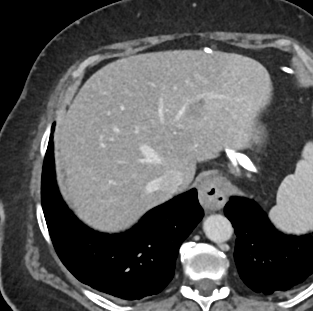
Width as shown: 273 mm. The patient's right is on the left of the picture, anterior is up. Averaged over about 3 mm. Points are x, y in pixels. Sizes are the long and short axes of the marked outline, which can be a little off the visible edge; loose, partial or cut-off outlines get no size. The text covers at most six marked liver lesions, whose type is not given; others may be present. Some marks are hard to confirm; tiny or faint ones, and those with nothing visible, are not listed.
CT abdomen, portal venous phase, axial image, soft-tissue window, W 400 L 40.
{"findings": "A hypoattenuating lesion is seen in the left lobe. This slice passes near its upper end.", "appearance": "It measures about 70 HU against about 100 HU in the liver around it.", "position": "(194, 111).", "impression": "Hypoattenuating lesion in the left lobe on this slice."}